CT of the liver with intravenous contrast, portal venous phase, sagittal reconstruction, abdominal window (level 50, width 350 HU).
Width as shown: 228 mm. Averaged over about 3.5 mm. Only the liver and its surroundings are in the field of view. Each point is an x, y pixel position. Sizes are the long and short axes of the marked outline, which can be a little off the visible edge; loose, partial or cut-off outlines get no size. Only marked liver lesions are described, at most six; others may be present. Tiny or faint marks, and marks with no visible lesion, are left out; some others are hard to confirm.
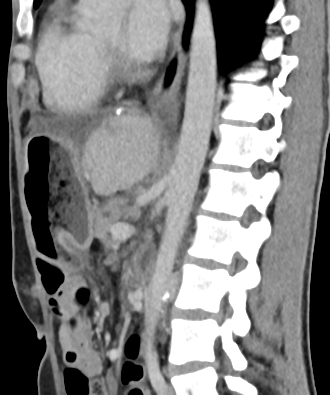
Oval hypoattenuating lesion in the left hepatic lobe, about 11 x 6 mm. Position: (111, 127).